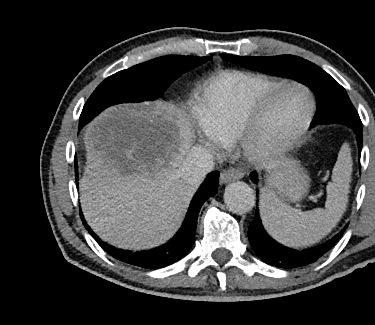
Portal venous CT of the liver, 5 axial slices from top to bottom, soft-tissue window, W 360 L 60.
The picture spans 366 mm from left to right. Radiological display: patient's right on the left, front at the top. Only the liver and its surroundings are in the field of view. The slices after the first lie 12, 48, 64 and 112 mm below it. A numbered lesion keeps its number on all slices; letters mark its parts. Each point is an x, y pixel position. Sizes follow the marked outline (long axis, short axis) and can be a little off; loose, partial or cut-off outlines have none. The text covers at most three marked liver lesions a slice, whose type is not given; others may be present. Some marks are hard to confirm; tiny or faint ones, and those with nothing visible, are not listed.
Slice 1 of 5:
(1) This slice shows a large hypoattenuating, poorly enhancing lesion mainly in the right lobe, subcapsular. It measures about 40 HU against about 85 HU in the liver around it. Location on the image: (150, 136).
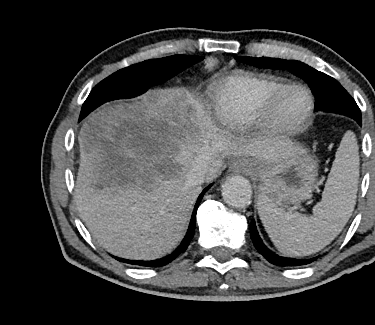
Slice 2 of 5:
(1) A poorly enhancing, hypoattenuating lesion is seen mainly in the right lobe; it measures about 130 by 101 mm on this slice. Its attenuation is about 45 HU; the adjacent liver is about 85 HU.
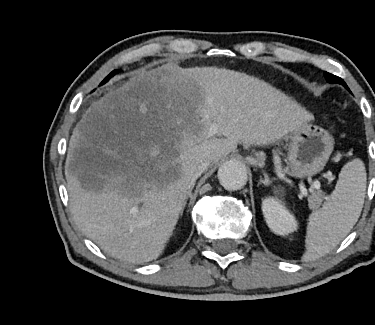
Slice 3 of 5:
(1) There is a hypoattenuating, poorly enhancing lesion mostly in the right hepatic lobe, measuring about 156 by 108 mm. It is hypoattenuating to the liver parenchyma by about 50 HU (40 versus 90 HU).
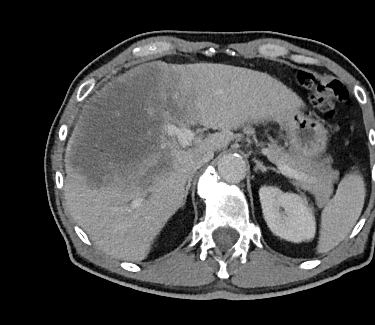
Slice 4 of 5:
(1) Hypoattenuating, poorly enhancing mass mainly in the right lobe, about 142 by 106 mm. It measures about 35 HU against about 90 HU in the liver around it.
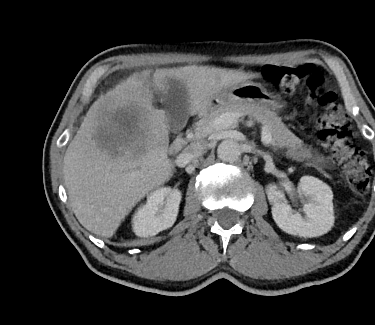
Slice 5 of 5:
(1) This slice shows a large poorly enhancing, hypoattenuating mass in the right hepatic lobe. This slice passes near its lower end. Its attenuation is about 45 HU; the adjacent liver is about 85 HU. Position: (122, 132).
Conclusion: The scan holds one marked liver lesion in the right lobe.